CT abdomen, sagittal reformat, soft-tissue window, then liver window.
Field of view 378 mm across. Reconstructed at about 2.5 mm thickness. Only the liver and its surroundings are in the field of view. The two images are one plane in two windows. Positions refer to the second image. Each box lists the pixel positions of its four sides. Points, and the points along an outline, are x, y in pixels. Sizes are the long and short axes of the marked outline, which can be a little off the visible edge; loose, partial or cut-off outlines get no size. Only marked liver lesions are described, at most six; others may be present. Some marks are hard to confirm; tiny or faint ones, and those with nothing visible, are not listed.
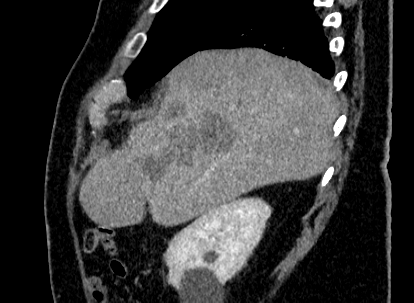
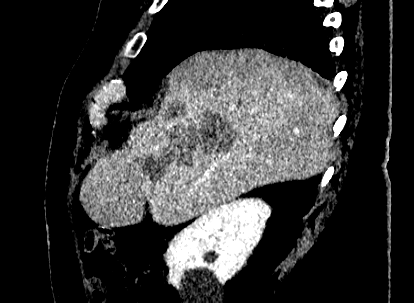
Large hypoattenuating mass in the right liver lobe. Its attenuation is about 45 HU; the adjacent liver is about 80 HU. Its outline is notched, as when neighboring lesions touch. It lies at (215, 136).